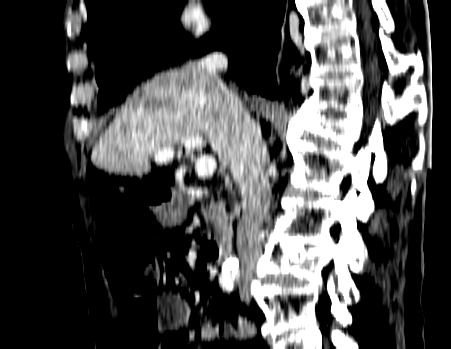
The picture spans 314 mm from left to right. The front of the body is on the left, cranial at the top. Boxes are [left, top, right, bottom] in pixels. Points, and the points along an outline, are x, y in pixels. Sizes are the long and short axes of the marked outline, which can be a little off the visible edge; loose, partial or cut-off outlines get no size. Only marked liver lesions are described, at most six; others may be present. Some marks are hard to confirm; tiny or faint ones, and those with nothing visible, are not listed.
Liver CT, portal venous phase, sagittal reconstruction, liver window, W 150 L 80.
On this image: A hypoattenuating mass is seen in the left liver lobe. It measures about 90 HU against about 110 HU in the liver around it. It may consist of adjoining lesions. Location on the image: (159, 98).
Impression: Hypoattenuating mass in the left liver lobe.